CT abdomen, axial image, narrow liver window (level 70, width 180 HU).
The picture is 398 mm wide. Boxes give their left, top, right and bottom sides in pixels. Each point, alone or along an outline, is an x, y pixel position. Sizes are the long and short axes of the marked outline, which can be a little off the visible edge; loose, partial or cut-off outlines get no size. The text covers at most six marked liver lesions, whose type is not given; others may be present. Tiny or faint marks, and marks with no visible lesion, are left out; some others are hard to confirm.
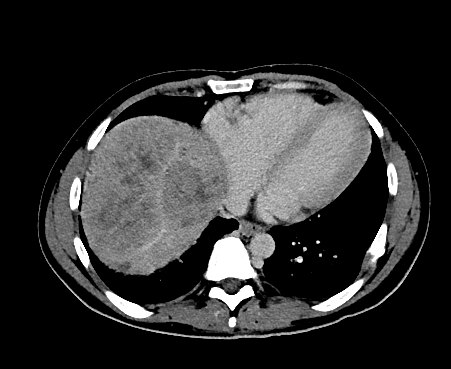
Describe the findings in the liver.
This slice shows a mildly hypoattenuating mass lesion in the liver, about 137 x 111 mm.
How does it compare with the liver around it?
It is hypoattenuating to the liver parenchyma by about 15 HU (65 versus 80 HU).
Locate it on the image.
It lies within left=83, top=119, right=228, bottom=265.